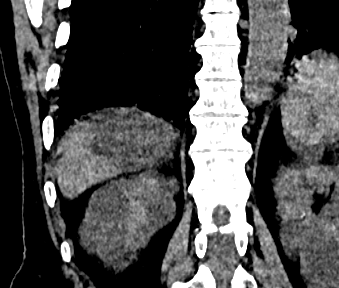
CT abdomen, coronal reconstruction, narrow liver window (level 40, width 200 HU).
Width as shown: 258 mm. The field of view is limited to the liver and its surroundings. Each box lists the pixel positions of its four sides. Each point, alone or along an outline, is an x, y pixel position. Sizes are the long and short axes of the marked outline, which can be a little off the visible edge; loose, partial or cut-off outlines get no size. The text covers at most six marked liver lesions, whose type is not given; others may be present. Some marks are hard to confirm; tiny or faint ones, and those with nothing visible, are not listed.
FINDINGS: There is a focal lesion in the right hepatic lobe, measuring about 6.0 x 5.1 cm. Outline: (105, 108) (137, 109) (160, 124) (161, 135) (157, 144) (153, 152) (141, 166) (135, 169) (118, 170) (104, 161) (94, 160) (89, 157) (87, 143) (92, 122) (99, 112).
Summary: Focal lesion, 6.0 cm, in the right hepatic lobe.